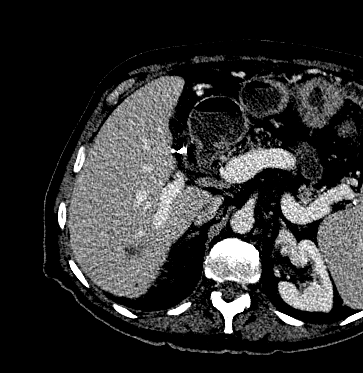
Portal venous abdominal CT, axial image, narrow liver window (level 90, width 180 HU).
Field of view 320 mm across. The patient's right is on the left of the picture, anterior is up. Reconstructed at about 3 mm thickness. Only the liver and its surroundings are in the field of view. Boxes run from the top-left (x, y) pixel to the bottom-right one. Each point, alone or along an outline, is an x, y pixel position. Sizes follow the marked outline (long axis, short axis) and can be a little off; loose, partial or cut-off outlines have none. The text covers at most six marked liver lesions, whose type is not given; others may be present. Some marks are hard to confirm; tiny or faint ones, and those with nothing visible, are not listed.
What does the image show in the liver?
Ovoid hypoattenuating, poorly enhancing focal lesion in the right hepatic lobe, posteriorly. This slice passes near its upper end.
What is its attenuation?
It is hypoattenuating to the liver parenchyma by about 50 HU (45 versus 95 HU).
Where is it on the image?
Location on the image: (131, 250).